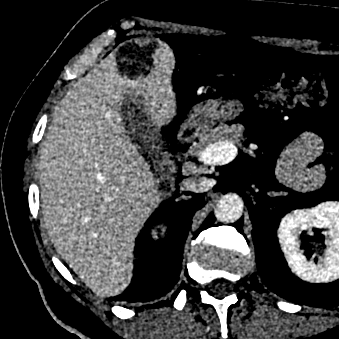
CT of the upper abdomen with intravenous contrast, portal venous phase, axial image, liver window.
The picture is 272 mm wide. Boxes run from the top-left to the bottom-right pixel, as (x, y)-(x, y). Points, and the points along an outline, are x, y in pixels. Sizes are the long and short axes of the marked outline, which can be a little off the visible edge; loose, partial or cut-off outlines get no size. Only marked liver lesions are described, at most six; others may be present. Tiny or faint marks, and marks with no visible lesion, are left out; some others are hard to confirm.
Rounded hypoattenuating focal lesion in the liver, about 39 by 33 mm. Its attenuation is about 20 HU; the adjacent liver is about 100 HU. Position: (116, 40)-(157, 79).